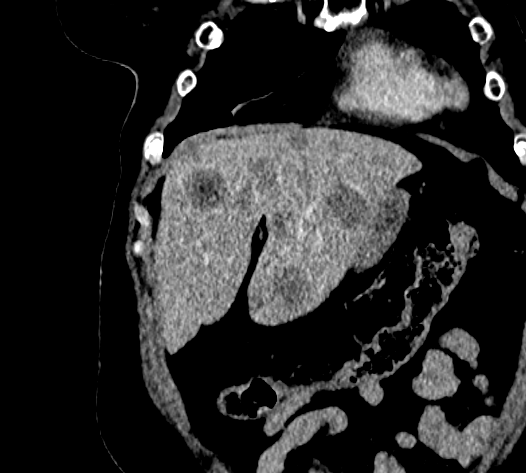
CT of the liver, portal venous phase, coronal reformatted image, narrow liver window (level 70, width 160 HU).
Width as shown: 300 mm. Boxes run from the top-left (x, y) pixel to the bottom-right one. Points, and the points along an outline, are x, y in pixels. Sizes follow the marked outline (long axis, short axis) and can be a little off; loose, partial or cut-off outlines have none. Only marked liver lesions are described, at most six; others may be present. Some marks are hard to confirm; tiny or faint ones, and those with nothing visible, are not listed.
There are at least seven marked areas on this plane; they are parts of at least five liver lesions. (1) Round hypoattenuating lesion, 28 by 24 mm, in the left liver lobe, within (324, 182) to (368, 227). (2a) 25 by 24 mm rounded poorly enhancing, hypoattenuating part in the liver, within (185, 168) to (226, 209). (3) Hypoattenuating lesion, 22 by 20 mm, mostly in the left hepatic lobe, within (273, 268) to (308, 304). (2b) 20 by 14 mm ovoid hypoattenuating part in the liver, within (250, 156) to (277, 188). (4) 16 by 11 mm hypoattenuating focal lesion in the left lobe, within (270, 214) to (290, 239). (5) Hypoattenuating focal lesion in the left hepatic lobe, at (297, 139). Only its margin lies in this plane. Lesion 1 measures about 55 HU against about 75 HU in the liver around it.